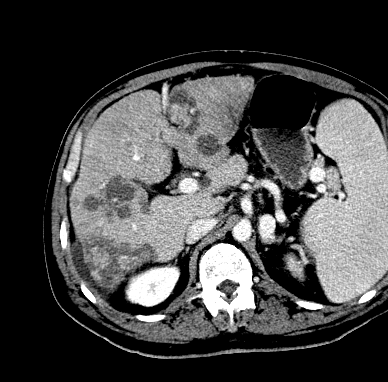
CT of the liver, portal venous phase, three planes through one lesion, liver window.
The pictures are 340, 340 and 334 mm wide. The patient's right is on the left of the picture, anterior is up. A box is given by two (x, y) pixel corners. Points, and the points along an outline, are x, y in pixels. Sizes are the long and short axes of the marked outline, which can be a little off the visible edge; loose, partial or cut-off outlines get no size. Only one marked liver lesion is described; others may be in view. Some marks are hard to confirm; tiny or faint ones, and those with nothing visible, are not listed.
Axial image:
This slice shows a hypoattenuating lesion in the left hepatic lobe, about 23 x 19 mm. Its attenuation is about 30 HU; the adjacent liver is about 75 HU. Position: (197, 134)-(221, 155).
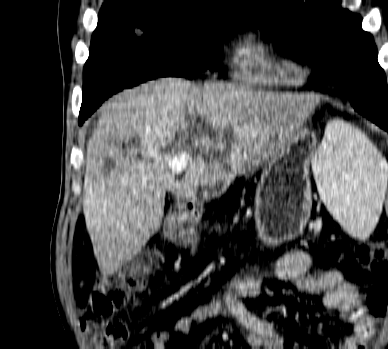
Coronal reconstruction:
Position: (207, 191).
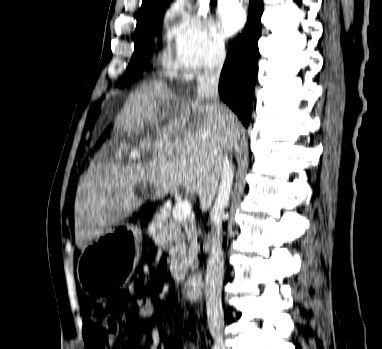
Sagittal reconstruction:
20 x 19 mm. Location on the image: (134, 180)-(155, 199).
Conclusion: Hypoattenuating lesion in the left hepatic lobe.